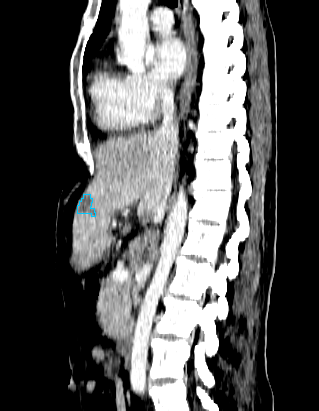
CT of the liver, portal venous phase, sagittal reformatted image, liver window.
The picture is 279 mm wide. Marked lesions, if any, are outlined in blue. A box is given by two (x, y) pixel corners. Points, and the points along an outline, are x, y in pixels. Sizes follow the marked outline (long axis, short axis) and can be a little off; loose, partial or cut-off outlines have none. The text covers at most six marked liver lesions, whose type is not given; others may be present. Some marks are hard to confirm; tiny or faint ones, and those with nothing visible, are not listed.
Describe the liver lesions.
This plane shows a hypoattenuating focal lesion in the left hepatic lobe, about 19 by 13 mm.
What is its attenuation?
It is hypoattenuating to the liver parenchyma by about 40 HU (60 versus 100 HU).